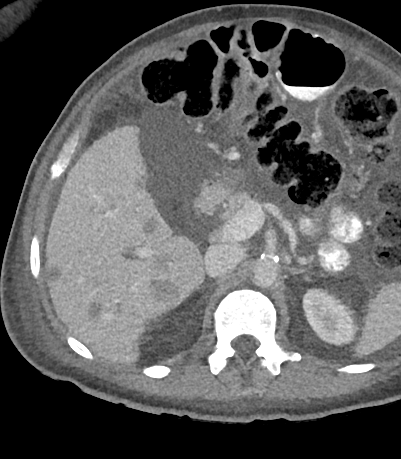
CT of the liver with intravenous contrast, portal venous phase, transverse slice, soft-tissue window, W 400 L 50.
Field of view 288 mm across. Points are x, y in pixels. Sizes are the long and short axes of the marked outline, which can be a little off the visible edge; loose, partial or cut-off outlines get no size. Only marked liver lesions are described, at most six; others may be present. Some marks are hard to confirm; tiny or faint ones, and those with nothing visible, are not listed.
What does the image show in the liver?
Six focal liver lesions are marked on this slice. (1) 23 x 18 mm hypoattenuating lesion in the right hepatic lobe, at (163, 290). (2) Round hypoattenuating focal lesion, 14 x 12 mm, in the right lobe, at (161, 262). (3) 13 x 10 mm hypoattenuating lesion in the right lobe, at (151, 224). (4) Poorly enhancing, hypoattenuating lesion, 12 x 10 mm, in the right lobe, at (53, 273). (5) Hypoattenuating, poorly enhancing lesion, 12 x 9 mm, in the right liver lobe, posteriorly, at (95, 309). (6) Hypoattenuating lesion, in the liver, at (141, 183). It is larger on the slices above.
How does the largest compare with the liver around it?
Lesion 1's attenuation is about 70 HU; the adjacent liver is about 105 HU.